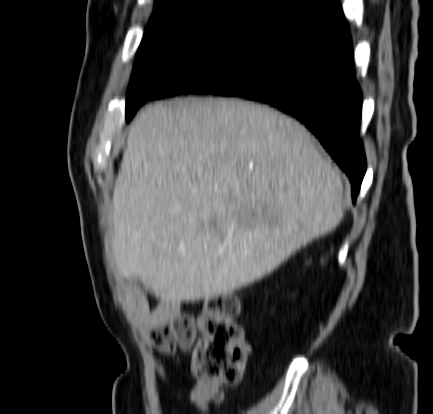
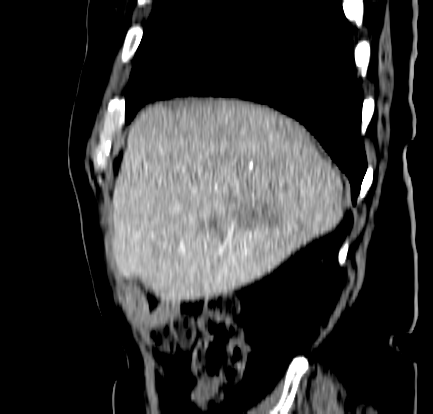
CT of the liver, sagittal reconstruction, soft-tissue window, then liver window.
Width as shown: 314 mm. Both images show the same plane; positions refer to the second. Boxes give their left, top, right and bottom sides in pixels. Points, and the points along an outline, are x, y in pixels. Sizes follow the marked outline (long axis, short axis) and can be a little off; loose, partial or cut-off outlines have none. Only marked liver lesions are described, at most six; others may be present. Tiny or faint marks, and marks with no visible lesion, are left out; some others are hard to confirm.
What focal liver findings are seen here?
There is a large lobulated hypoattenuating mass lesion in the right hepatic lobe.
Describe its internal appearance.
Its attenuation is about 70 HU; the adjacent liver is about 90 HU. Its outline is notched, as when neighboring lesions touch.
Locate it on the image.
Position: (246, 210).